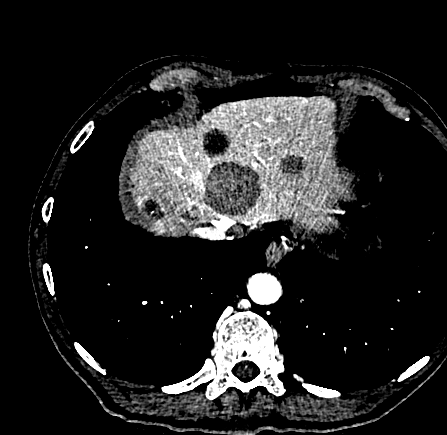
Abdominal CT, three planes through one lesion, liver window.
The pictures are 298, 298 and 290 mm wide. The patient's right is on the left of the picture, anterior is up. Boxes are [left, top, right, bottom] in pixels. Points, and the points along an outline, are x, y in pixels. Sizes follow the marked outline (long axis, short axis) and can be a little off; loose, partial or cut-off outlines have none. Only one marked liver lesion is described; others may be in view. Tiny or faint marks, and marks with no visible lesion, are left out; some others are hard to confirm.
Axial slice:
There is a rounded hypoattenuating mass mainly in the left lobe, measuring about 39 by 38 mm. It measures about 85 HU against about 145 HU in the liver around it. It is well defined. Location on the image: [205, 162, 259, 215].
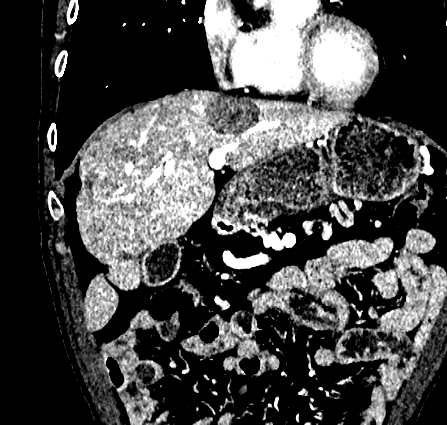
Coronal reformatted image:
36 by 28 mm. It lies within [206, 93, 259, 134].
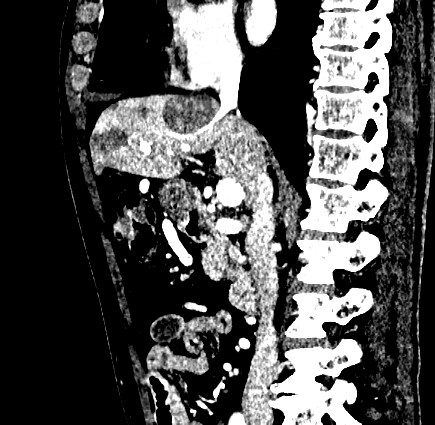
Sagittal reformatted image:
36 by 27 mm. Its bounding box is [162, 93, 215, 133].
IMPRESSION: The lesion is 3.7 x 3.6 x 2.9 cm in extent (transverse x anteroposterior x craniocaudal), about 20 mL.